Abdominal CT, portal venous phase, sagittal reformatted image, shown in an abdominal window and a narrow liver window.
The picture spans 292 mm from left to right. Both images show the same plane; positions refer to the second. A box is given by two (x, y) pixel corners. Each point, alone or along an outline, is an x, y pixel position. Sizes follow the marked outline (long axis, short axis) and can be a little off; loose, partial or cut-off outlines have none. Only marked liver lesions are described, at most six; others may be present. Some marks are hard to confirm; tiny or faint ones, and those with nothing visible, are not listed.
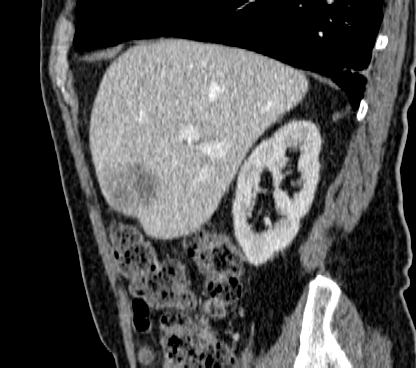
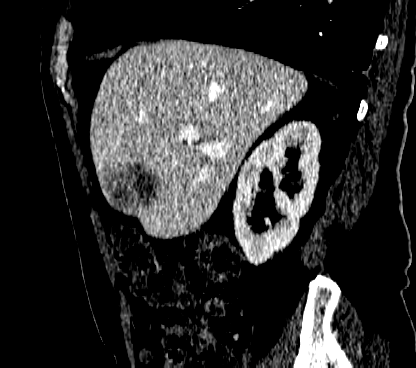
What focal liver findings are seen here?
A rounded hypoattenuating mass lesion is seen in the liver; it measures about 39 by 34 mm on this plane.
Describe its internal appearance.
Its attenuation is about 65 HU; the adjacent liver is about 115 HU. It enhances only in part, measuring from about 30 to 95 HU.
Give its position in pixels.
It lies within (104, 162)-(158, 209).